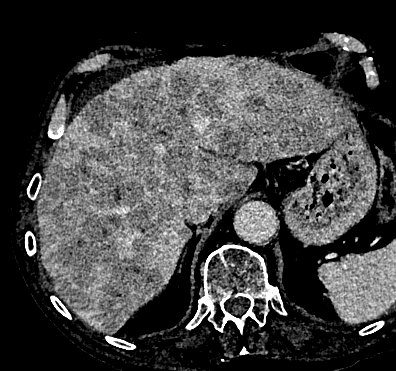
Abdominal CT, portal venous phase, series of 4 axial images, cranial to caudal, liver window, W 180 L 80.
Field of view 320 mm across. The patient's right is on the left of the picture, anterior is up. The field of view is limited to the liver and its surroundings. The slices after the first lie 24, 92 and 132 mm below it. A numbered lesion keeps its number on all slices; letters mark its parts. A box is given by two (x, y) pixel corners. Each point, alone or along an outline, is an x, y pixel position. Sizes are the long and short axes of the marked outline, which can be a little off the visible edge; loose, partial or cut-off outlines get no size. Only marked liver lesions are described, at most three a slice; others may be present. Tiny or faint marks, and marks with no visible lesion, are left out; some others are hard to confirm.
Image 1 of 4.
This slice shows at least three marked areas that join into one lesion outside it. (1a) Large hypoattenuating part, in the liver, at (153, 111). (1b) Large hypoattenuating part in the right hepatic lobe, at (84, 257). (1c) Hypoattenuating part in the right liver lobe, at (71, 148). Part 1a measures about 70 HU against about 90 HU in the liver around it. It could be a cluster of lesions or two adjacent lesions that have merged.
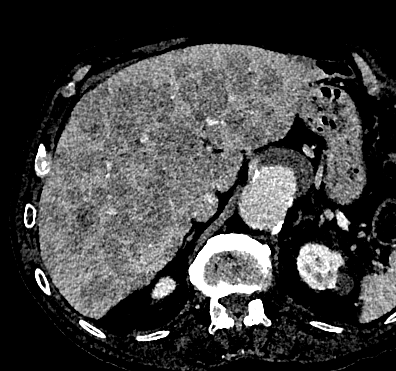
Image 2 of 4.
This slice shows at least five marked areas that join into one lesion outside it. (1a) Large hypoattenuating part in the liver, at (119, 117). (1b) 51 x 28 mm hypoattenuating part in the left lobe, within (226, 51)-(281, 95). (1c) Mildly hypoattenuating part, in the left liver lobe, at (250, 134). Part 1a is hypoattenuating to the liver parenchyma by about 20 HU (70 versus 90 HU). It could be a cluster of lesions or two adjacent lesions that have merged.
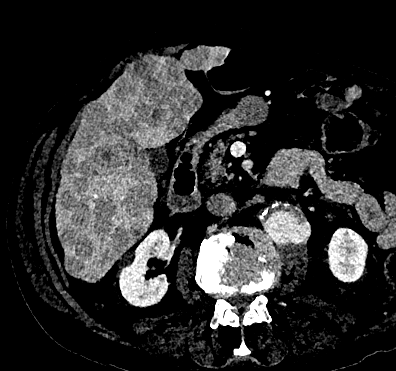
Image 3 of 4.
One marked liver lesion appears as two separate parts on this slice. (1a) Large hypoattenuating part, mainly in the right lobe, subcapsular, at (150, 84). (1b) 21 x 15 mm hypoattenuating part in the left liver lobe, subcapsular, within (184, 48)-(207, 66). Part 1a's attenuation is about 75 HU; the adjacent liver is about 100 HU. It could be a cluster of lesions or two adjacent lesions that have merged.
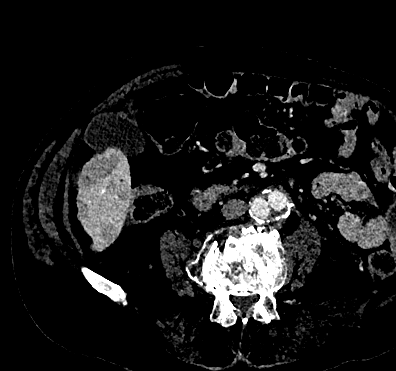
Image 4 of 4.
Three marked liver lesions are seen on this slice. (1) Hypoattenuating mass lesion, in the right liver lobe, at (100, 170). It is larger on the slices above. (2) 14 x 11 mm hypoattenuating focal lesion in the right liver lobe, within (101, 226)-(116, 240). (3) Hypoattenuating focal lesion in the right liver lobe, subcapsular, at (81, 206). This slice passes near its lower end. Lesion 1 measures about 75 HU against about 100 HU in the liver around it. It may consist of adjoining lesions.
Summary: Marked liver lesions in both lobes; areas that are separate on one slice join above or below it.